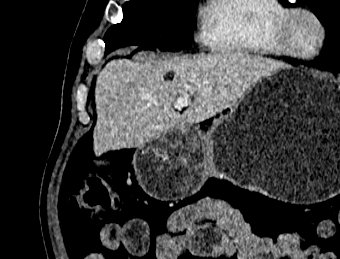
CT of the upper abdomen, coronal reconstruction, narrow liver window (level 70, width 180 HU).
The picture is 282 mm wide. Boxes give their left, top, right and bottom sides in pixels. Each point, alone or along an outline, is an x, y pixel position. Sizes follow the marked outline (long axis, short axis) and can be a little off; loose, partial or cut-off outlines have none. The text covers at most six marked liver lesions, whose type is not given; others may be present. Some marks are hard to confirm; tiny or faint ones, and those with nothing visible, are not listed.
There is a hypoattenuating lesion in the liver, measuring about 1.1 x 0.9 cm. It is hypoattenuating to the liver parenchyma by about 80 HU (10 versus 90 HU). It is well circumscribed. Its edge follows (169, 70) (173, 71) (174, 75) (171, 80) (164, 80) (163, 77) (164, 73).